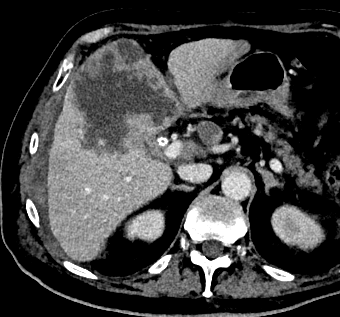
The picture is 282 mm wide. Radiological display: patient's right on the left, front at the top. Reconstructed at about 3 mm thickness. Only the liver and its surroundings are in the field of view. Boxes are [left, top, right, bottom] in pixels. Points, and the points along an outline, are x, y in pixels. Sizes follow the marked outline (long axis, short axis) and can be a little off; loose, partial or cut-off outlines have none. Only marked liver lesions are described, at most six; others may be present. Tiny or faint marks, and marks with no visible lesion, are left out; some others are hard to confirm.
CT of the liver with intravenous contrast, portal venous phase, axial slice, narrow liver window (level 70, width 200 HU).
- Findings: Hypoattenuating, poorly enhancing lesion in the liver, about 98 x 90 mm.
- Appearance: It is hypoattenuating to the liver parenchyma by about 60 HU (35 versus 95 HU).
- Position: It lies within [72, 40, 178, 153].
- Impression: Hypoattenuating, poorly enhancing lesion in the liver, 9.8 cm on this slice.